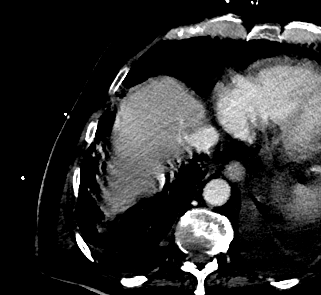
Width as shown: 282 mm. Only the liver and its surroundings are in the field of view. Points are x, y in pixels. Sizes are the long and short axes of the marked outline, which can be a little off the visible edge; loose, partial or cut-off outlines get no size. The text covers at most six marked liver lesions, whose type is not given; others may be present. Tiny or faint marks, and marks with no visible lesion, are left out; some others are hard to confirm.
Abdominal CT, portal venous phase, axial slice, narrow liver window (level 80, width 180 HU).
No liver lesion is outlined on this slice.